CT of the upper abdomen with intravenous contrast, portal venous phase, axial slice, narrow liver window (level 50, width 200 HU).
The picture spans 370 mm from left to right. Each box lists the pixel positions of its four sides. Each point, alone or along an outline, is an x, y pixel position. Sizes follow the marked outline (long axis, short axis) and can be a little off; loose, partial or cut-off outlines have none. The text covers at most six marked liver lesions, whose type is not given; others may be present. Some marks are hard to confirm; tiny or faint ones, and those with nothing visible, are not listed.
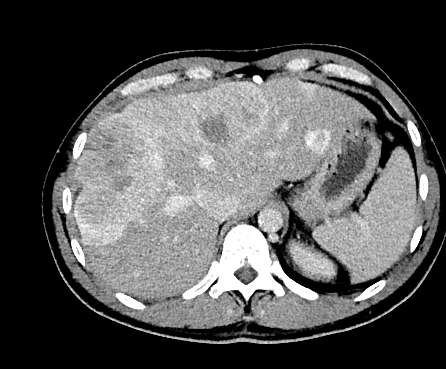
Three marked liver lesions are seen on this slice. (1) Large nearly isoattenuating lesion in the right lobe, at (115, 178). (2) Mass lesion with heterogeneous contrast enhancement mostly in the left hepatic lobe, at (228, 116). (3) Hyperattenuating lesion, 21 by 18 mm, in the left liver lobe, within left=305, top=131, right=329, bottom=151. Lesion 1 measures about 85 HU against about 80 HU in the liver around it.